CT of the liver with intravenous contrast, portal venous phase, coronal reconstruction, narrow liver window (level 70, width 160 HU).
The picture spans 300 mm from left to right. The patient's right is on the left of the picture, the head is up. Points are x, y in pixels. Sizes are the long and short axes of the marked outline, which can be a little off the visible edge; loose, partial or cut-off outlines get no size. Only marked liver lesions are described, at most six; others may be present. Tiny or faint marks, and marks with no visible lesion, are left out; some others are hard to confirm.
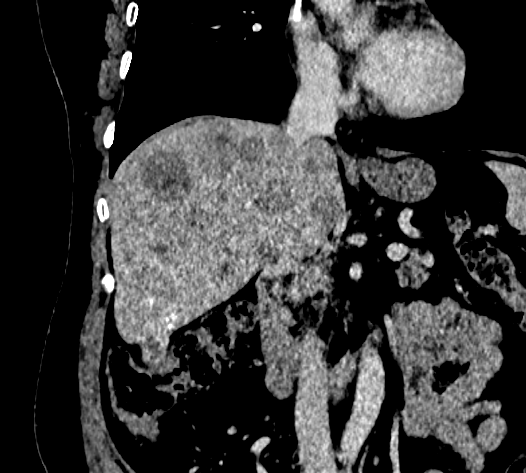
Ten marked liver lesions are seen on this plane. (1) Lobulated mildly hypoattenuating lesion mostly in the right hepatic lobe, 49 x 31 mm overall, at (227, 148). (2) 33 x 29 mm hypoattenuating lesion in the right lobe, at (166, 176). (3) 21 x 20 mm rounded mildly hypoattenuating lesion in the liver, at (274, 197). (4) Hypoattenuating lesion, 20 x 18 mm, in the liver, at (327, 208). (5) Poorly enhancing, hypoattenuating lesion in the liver, at (267, 253). (6) Poorly enhancing, hypoattenuating lesion, in the right hepatic lobe, at (164, 251). Only its margin lies in this plane. Lesion 1's attenuation is about 65 HU; the adjacent liver is about 80 HU. Its outline is notched, as when neighboring lesions touch.